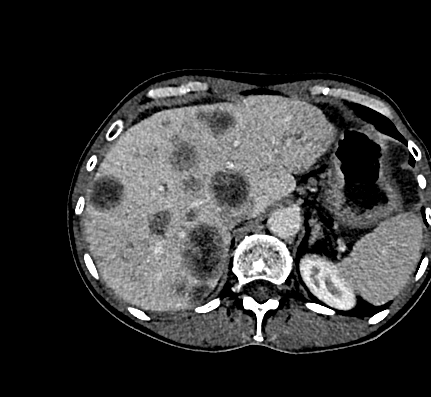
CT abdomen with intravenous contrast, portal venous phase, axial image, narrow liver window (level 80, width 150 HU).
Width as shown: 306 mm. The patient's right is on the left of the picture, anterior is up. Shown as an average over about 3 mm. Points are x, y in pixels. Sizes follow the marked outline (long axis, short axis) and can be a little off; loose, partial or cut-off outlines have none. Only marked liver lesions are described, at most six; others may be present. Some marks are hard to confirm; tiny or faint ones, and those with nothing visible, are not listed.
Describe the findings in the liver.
This slice shows seven marked areas, which belong to six liver lesions. (1) Lobulated hypoattenuating lesion in the liver, 55 x 32 mm overall, at (203, 254). (2) 31 x 26 mm poorly enhancing, hypoattenuating mass lesion in the liver, at (230, 189). (3) Lobulated hypoattenuating mass lesion in the liver, at (183, 158). It is larger on the slices above. (4a) Rounded poorly enhancing, hypoattenuating part in the right hepatic lobe, at (106, 193). This slice passes near its upper end. (5) Ovoid poorly enhancing, hypoattenuating focal lesion, 28 x 19 mm, in the liver, at (219, 122). (4b) Ovoid hypoattenuating, poorly enhancing part, in the right lobe, at (158, 223). This slice passes near its upper end.
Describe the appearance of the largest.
Lesion 1 measures about 50 HU against about 90 HU in the liver around it. It is partially enhancing, ranging from about 20 to 75 HU. It could be a cluster of lesions or two adjacent lesions that have merged.